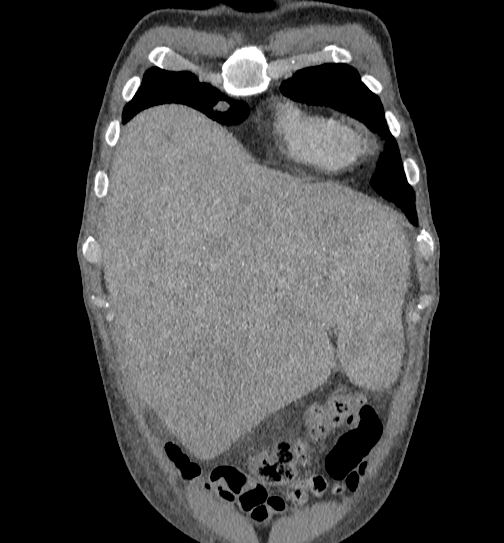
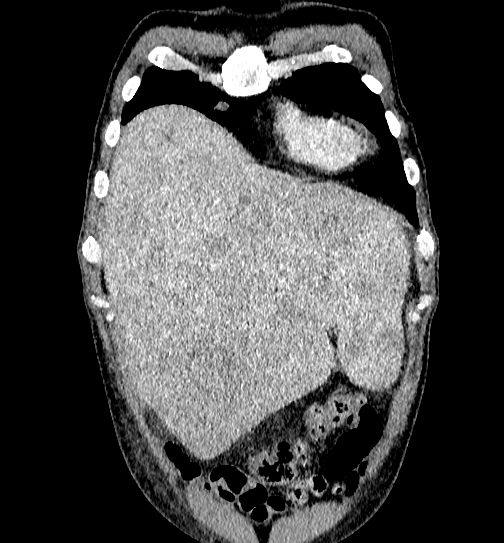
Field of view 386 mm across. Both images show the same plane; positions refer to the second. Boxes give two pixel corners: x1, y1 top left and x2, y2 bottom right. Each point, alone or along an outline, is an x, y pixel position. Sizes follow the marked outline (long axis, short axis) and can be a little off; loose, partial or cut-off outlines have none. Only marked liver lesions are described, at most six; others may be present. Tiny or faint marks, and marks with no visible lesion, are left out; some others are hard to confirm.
CT of the liver, coronal reformatted image, soft-tissue window, then liver window.
- Findings: There are at least eight marked areas on this plane; they are parts of at least seven liver lesions. (1) Lobulated heterogeneous lesion in the left hepatic lobe, at (254, 226). (2a) Mildly hypoattenuating part in the left hepatic lobe, at (387, 338). (2b) Lobulated slightly hypoattenuating part, in the left liver lobe, at (378, 287). (3) Faintly hypoattenuating focal lesion, in the left lobe, at (321, 284). (4) 2.0 x 1.6 cm mildly hypoattenuating lesion in the left liver lobe, outline 286,296 292,296 293,298 295,298 301,304 301,311 298,314 290,316 289,318 282,318 277,311 281,300. (5) Slightly hypoattenuating focal lesion, in the liver, at (156, 256).
- Appearance: Lesion 1's outline is notched, as when neighboring lesions touch.
- Impression: Multiple liver lesions.